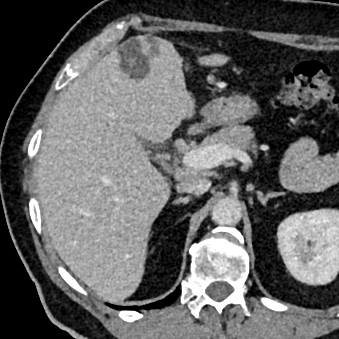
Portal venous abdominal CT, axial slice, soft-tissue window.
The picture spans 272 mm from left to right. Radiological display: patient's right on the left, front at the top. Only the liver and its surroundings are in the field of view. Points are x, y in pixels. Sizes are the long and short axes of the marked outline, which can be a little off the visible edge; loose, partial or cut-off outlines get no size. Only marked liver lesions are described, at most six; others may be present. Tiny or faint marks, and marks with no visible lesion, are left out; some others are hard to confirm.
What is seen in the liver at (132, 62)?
Oval hypoattenuating focal lesion in the liver, about 33 x 23 mm. It is hypoattenuating to the liver parenchyma by about 80 HU (20 versus 100 HU). It is well defined.
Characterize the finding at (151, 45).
Hypoattenuating, poorly enhancing lesion in the left hepatic lobe. It is hypoattenuating to the liver parenchyma by about 55 HU (45 versus 100 HU).